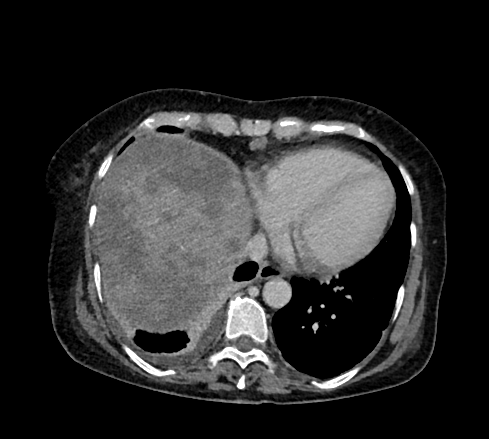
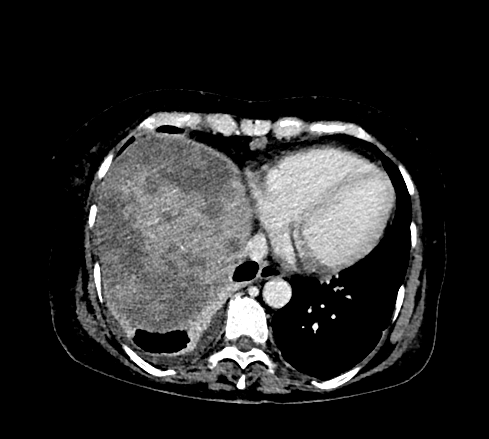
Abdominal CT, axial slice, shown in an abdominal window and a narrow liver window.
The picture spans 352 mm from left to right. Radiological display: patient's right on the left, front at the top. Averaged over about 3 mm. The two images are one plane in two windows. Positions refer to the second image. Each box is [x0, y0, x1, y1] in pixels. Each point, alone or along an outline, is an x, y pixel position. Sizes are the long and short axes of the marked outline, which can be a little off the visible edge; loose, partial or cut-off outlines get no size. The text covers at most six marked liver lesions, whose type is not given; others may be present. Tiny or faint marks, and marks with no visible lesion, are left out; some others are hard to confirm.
FINDINGS: This slice shows three marked areas that join into one lesion outside it. (1a) Large hypoattenuating part mostly in the right hepatic lobe, at (176, 286). (1b) Large lobulated hypoattenuating part in the liver, at (196, 172). (1c) Hypoattenuating part in the liver, at (169, 217). Part 1a's attenuation is about 40 HU; the adjacent liver is about 65 HU. It could be a cluster of lesions or two adjacent lesions that have merged.